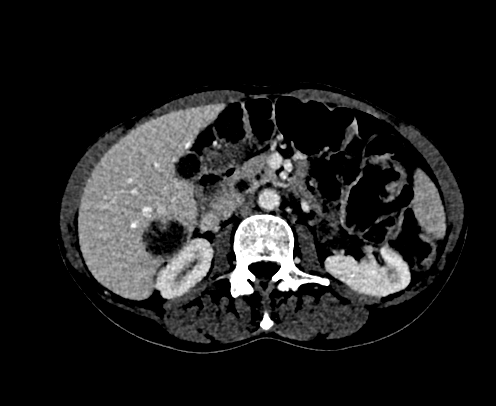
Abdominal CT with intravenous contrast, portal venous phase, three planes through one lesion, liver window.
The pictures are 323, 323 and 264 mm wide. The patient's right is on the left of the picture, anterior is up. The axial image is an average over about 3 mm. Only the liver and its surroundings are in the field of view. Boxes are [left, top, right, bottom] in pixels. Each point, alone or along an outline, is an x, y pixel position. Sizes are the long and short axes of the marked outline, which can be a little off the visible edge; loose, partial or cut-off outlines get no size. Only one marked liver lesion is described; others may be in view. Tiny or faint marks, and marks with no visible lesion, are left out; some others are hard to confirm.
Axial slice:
There is a hypoattenuating lesion in the right lobe, measuring about 30 by 25 mm. It measures about 25 HU against about 115 HU in the liver around it. It lies within [143, 220, 187, 257].
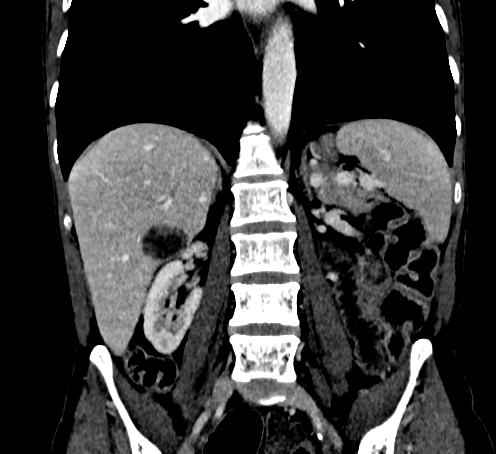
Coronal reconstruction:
30 by 25 mm. It lies within [142, 224, 187, 260].
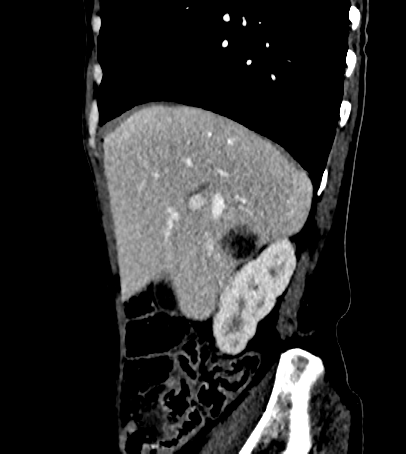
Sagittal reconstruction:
25 by 23 mm. Location on the image: [220, 224, 257, 259].
Impression: The lesion has a longest axial diameter of 30 mm over all slices, spans 24 mm from top to bottom and holds about 8.5 mL.